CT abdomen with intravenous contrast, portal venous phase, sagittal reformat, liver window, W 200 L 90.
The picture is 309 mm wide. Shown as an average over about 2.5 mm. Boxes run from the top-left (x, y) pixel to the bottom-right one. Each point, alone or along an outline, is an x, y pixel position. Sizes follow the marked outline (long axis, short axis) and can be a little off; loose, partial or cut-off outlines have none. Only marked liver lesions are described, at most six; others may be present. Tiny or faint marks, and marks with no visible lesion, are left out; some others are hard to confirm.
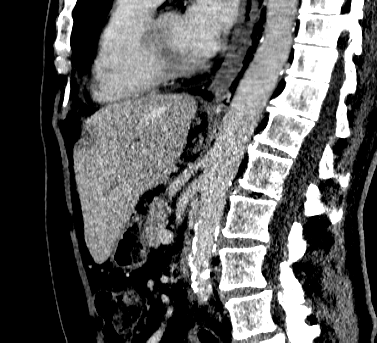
FINDINGS: There is a hypoattenuating focal lesion in the left liver lobe, subcapsular. It is hypoattenuating to the liver parenchyma by about 30 HU (75 versus 105 HU). It lies at (88, 136).
IMPRESSION: Hypoattenuating focal lesion in the left liver lobe on this plane.